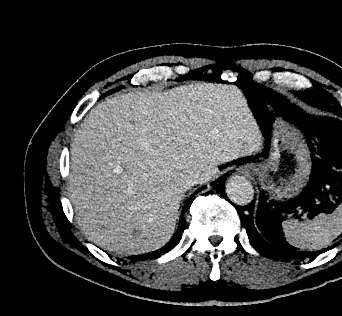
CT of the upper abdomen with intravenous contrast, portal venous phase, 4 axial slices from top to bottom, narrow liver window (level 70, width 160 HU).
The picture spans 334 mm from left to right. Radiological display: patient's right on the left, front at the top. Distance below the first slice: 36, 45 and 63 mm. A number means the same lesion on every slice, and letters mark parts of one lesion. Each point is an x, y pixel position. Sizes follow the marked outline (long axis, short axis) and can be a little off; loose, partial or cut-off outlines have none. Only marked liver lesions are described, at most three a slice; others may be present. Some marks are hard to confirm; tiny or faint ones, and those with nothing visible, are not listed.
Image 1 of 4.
(1) Hypoattenuating lesion in the right hepatic lobe, about 8 by 6 mm. It is too small to characterize. It lies at (136, 232).
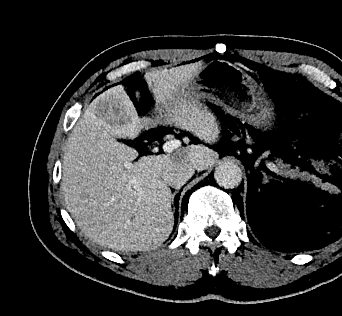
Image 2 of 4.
(2) A hypoattenuating lesion is seen in the right lobe; it measures about 38 by 30 mm on this slice. It is hypoattenuating to the liver parenchyma by about 20 HU (75 versus 95 HU).
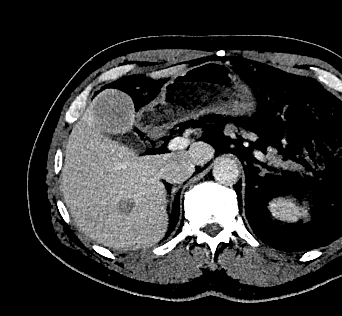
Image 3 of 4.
This slice shows two marked liver lesions. (2) 42 by 38 mm rounded mildly hypoattenuating mass mainly in the right lobe, abutting the liver capsule, at (114, 111). (3) Round hypoattenuating lesion, in the right liver lobe, at (125, 206). This slice passes near its upper end. Lesion 2 is hypoattenuating to the liver parenchyma by about 10 HU (65 versus 75 HU).
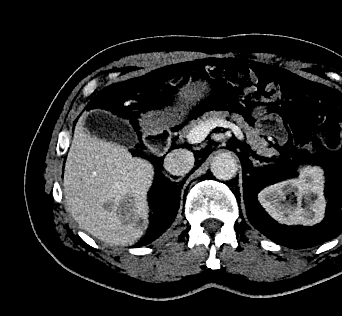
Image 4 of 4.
(3) There is a hypoattenuating mass lesion in the right lobe, measuring about 45 by 28 mm overall. Its attenuation is about 65 HU; the adjacent liver is about 90 HU. It could be a cluster of lesions or two adjacent lesions that have merged.
IMPRESSION: These slices show three marked liver lesions in the right lobe. The largest by volume has a longest axial diameter of 42 mm over all slices, spans 30 mm from top to bottom and holds about 23 mL.